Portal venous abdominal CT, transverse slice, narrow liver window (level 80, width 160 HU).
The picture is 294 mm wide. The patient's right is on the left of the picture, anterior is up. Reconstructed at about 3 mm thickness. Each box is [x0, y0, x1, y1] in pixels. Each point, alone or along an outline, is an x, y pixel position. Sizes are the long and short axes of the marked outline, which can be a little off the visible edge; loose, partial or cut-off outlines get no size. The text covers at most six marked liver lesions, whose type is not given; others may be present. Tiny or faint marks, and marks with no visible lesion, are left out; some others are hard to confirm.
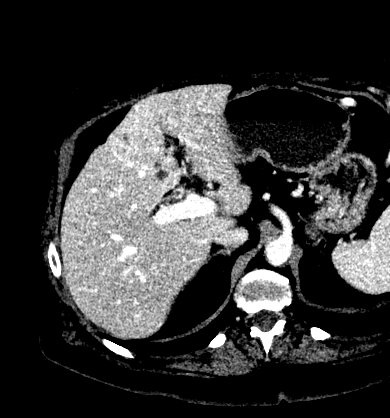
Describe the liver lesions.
This slice shows a hypoattenuating lesion in the right hepatic lobe, about 8 mm.
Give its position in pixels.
Location on the image: [157, 170, 166, 179].